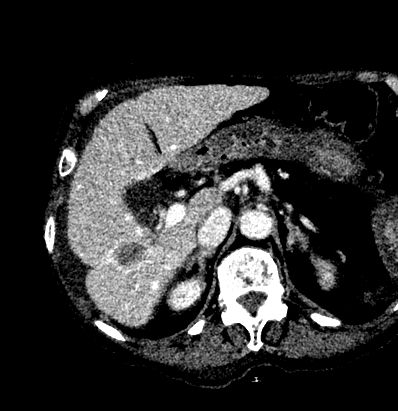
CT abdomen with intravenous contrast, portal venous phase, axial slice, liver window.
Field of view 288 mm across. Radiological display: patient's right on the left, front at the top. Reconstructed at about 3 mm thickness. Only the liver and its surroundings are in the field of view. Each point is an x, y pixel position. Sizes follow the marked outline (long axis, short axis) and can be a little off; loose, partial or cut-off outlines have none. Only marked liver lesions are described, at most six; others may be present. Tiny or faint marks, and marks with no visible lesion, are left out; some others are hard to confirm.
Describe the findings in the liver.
Oval hypoattenuating lesion in the right lobe, about 22 by 16 mm.
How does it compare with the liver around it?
It measures about 65 HU against about 110 HU in the liver around it.